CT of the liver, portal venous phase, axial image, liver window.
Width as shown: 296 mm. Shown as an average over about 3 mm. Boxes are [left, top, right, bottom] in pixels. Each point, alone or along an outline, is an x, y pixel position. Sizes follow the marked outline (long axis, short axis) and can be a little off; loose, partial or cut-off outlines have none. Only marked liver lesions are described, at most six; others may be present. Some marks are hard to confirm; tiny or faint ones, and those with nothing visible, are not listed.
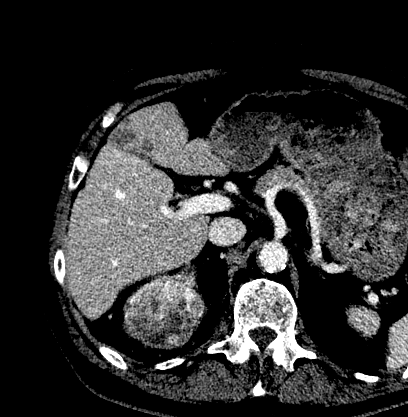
Findings: This slice shows two marked liver lesions. (1) Hypoattenuating focal lesion, in the right hepatic lobe, anteriorly, at (127, 137). (2) 9 mm hypoattenuating focal lesion in the liver, within [141, 141, 152, 152]. Lesion 1 is hypoattenuating to the liver parenchyma by about 35 HU (60 versus 95 HU).
Impression: Two liver lesions on this slice.